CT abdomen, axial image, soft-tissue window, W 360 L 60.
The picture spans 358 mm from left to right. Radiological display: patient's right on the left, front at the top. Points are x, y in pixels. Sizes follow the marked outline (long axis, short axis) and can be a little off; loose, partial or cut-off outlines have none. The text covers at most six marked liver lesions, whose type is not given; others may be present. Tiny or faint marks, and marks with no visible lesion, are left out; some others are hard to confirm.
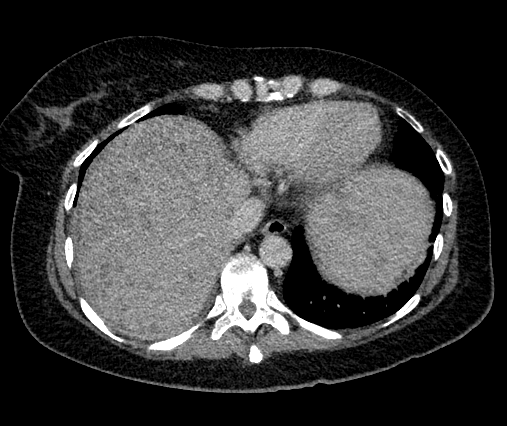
Description: This slice shows a hypoattenuating lesion in the liver, about 7 mm. At this size it is too small to characterize. It lies at (181, 147).
Conclusion: Hypoattenuating lesion in the liver, up to 7 mm here.